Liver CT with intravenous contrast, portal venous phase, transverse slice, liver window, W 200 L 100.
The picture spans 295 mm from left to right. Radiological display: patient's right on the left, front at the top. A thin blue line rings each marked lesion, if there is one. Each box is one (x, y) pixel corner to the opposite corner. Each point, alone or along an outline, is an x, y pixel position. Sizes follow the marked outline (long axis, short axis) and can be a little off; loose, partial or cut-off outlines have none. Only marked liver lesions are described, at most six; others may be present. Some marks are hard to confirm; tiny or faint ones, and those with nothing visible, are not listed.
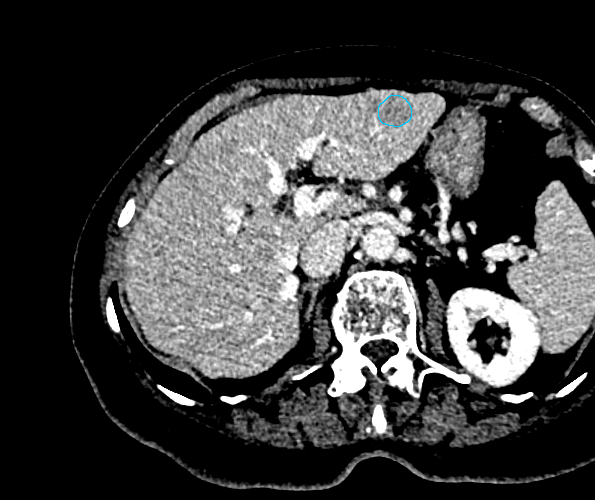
Description: There is a rounded hypoattenuating lesion in the left hepatic lobe, measuring about 16 x 15 mm. Its attenuation is about 110 HU; the adjacent liver is about 130 HU.
Conclusion: Rounded hypoattenuating lesion in the left hepatic lobe, up to 1.6 cm here.